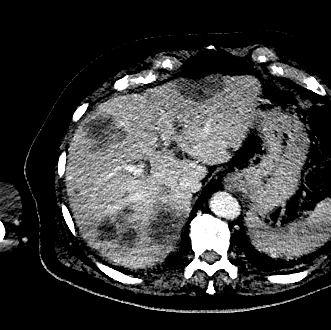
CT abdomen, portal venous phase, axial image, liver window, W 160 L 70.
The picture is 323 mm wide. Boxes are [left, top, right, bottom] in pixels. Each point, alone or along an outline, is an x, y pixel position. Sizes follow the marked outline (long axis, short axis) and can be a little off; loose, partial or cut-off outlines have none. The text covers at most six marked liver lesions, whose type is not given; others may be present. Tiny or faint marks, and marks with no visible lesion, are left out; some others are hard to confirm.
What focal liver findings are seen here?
There are seven marked areas on this slice; they are parts of six liver lesions. (1) Hypoattenuating lesion, in the left liver lobe, at (201, 86). (2a) Poorly enhancing, hypoattenuating part, 4.4 x 3.8 cm, mainly in the right lobe, outline 158,201 167,203 172,208 177,211 183,212 185,214 185,218 181,226 178,236 172,242 167,245 160,245 154,243 151,241 147,235 146,228 149,219 153,213 154,205. (2b) Poorly enhancing, hypoattenuating part, 4.5 x 3.9 cm overall, in the right liver lobe, toward the back, outline 125,206 130,207 132,210 132,213 128,218 128,222 139,234 139,238 137,242 130,247 126,246 121,247 110,241 98,240 96,237 97,227 101,220 105,217 113,216. (3) Hypoattenuating, poorly enhancing lesion, 4.3 x 3.7 cm, in the right liver lobe, outline 98,114 105,114 111,116 114,121 115,126 117,128 122,129 125,132 125,137 121,141 110,145 105,151 95,150 93,148 92,143 86,136 85,132 83,130 83,124 88,119 92,118. (4) Oval hypoattenuating lesion, 1.3 x 0.9 cm, in the liver, outline 174,122 178,122 182,126 182,131 180,133 177,133 175,131 173,126. (5) Hypoattenuating lesion in the left liver lobe, at (230, 150). This slice passes near its lower end.